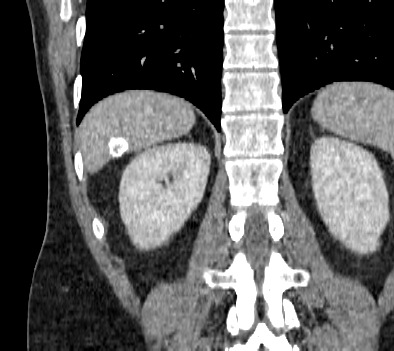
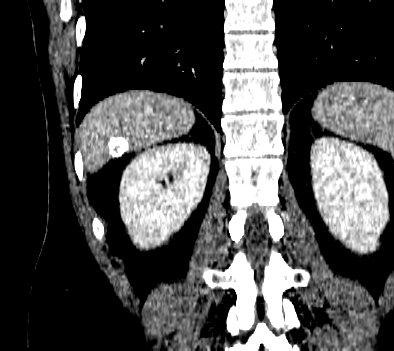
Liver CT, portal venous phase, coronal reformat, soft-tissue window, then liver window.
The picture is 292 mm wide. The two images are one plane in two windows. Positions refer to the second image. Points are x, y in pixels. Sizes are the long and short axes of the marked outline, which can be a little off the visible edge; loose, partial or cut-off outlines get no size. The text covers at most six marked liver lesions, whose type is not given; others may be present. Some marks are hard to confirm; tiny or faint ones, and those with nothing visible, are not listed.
FINDINGS: A round markedly hyperattenuating lesion is seen in the right liver lobe, subcapsular; it measures about 15 by 14 mm on this plane. It contains markedly hyperattenuating material (over 500 HU).
IMPRESSION: Round markedly hyperattenuating lesion in the right liver lobe, up to 1.5 cm here.